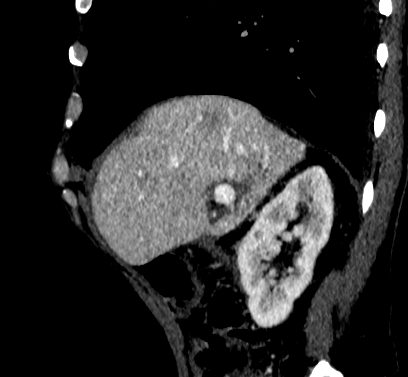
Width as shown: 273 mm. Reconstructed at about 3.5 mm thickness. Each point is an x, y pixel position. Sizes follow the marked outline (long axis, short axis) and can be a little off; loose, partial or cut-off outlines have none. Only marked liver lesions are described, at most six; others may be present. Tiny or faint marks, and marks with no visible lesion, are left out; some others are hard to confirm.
Abdominal CT, portal venous phase, sagittal reformatted image, liver window.
This plane shows a mildly hypoattenuating lesion in the liver, about 10 by 8 mm. It is hypoattenuating to the liver parenchyma by about 15 HU (105 versus 120 HU). It lies at (210, 121).